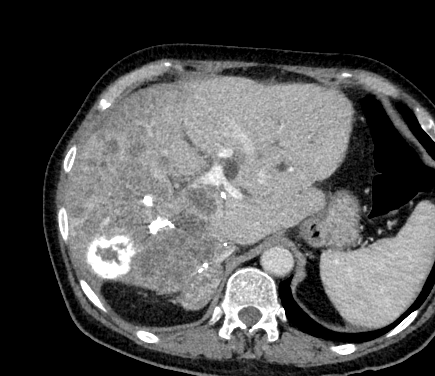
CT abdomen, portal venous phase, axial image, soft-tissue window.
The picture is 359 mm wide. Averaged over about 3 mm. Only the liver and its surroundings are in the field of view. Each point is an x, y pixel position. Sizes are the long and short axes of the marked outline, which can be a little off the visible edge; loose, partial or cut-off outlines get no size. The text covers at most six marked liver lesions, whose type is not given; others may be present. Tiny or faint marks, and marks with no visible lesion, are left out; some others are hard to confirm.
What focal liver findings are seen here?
Two focal liver lesions are marked on this slice. (1) Large lobulated heterogeneous mass mostly in the right hepatic lobe, at (129, 225). (2) Rounded hypoattenuating focal lesion, 10 by 8 mm, in the liver, at (164, 162).
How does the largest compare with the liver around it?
Lesion 1's outline is notched, as when neighboring lesions touch. It contains markedly hyperattenuating material (over 300 HU).